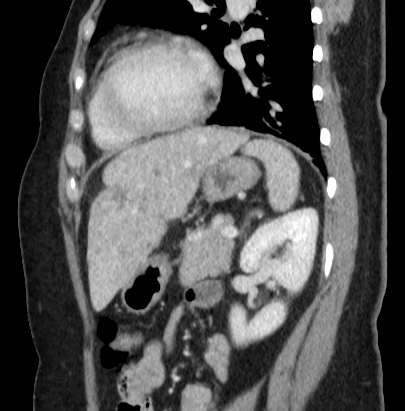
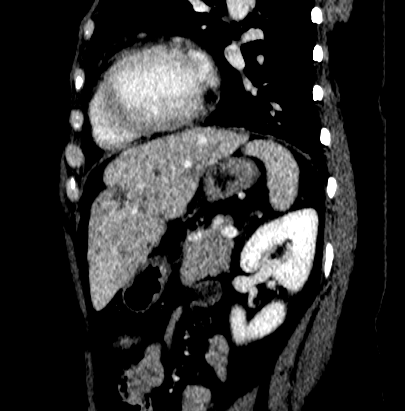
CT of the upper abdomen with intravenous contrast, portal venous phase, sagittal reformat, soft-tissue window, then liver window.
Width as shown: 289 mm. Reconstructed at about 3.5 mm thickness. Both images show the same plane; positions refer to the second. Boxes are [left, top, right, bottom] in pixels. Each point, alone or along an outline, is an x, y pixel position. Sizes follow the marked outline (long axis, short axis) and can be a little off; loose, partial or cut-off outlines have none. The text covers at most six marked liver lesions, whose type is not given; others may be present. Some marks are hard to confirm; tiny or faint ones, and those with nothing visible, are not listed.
Description: There is a hypoattenuating focal lesion in the left liver lobe, measuring about 13 by 11 mm. It measures about 65 HU against about 115 HU in the liver around it. It lies within [111, 186, 125, 203].
Conclusion: Hypoattenuating focal lesion in the left liver lobe, up to 1.3 cm here.